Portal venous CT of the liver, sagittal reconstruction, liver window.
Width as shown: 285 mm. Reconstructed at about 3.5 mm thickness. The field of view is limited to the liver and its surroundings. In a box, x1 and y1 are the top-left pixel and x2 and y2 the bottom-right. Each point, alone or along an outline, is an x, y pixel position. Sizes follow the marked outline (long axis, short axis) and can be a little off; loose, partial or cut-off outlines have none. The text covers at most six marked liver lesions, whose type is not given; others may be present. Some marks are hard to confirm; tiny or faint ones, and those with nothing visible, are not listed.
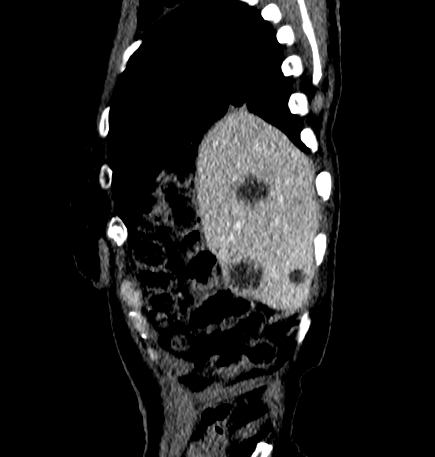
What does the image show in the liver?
Three focal liver lesions are marked on this plane. (1) 2.5 x 2.1 cm round hypoattenuating, poorly enhancing lesion in the right hepatic lobe, within x1=228 y1=260 x2=263 y2=291. (2) 2.2 x 2.2 cm rounded poorly enhancing, hypoattenuating lesion in the right lobe, within x1=236 y1=174 x2=269 y2=207. (3) 1.1 x 1.0 cm round hypoattenuating lesion in the right lobe, toward the back, within x1=290 y1=269 x2=305 y2=283.
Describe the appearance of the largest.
Lesion 1 is hypoattenuating to the liver parenchyma by about 65 HU (35 versus 100 HU).